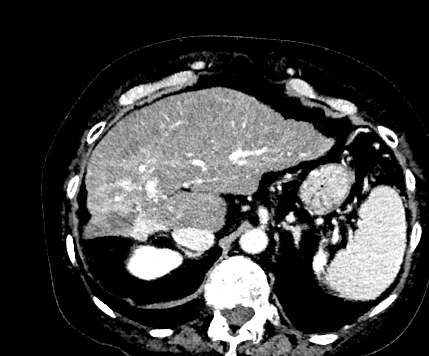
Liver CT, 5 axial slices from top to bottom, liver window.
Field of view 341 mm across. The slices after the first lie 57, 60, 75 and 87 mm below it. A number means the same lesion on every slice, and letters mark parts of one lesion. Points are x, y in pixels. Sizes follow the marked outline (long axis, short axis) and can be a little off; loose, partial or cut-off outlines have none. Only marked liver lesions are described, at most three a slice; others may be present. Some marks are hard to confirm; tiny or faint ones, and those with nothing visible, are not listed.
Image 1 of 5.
(1) This slice shows a hypoattenuating lesion in the liver. It measures about 40 HU against about 70 HU in the liver around it. Location on the image: (125, 221).
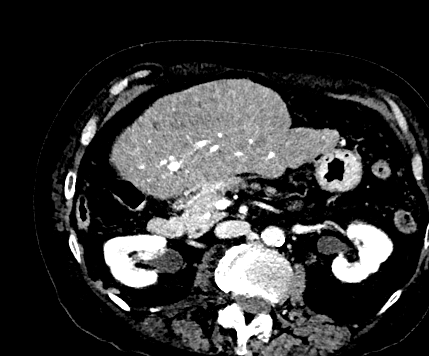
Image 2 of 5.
Two focal liver lesions are marked on this slice. (2) 6 by 4 mm hypoattenuating focal lesion in the liver, at (155, 124). (3) 4 mm hypoattenuating focal lesion in the liver, at (181, 124). At this size, both are too small to characterize.
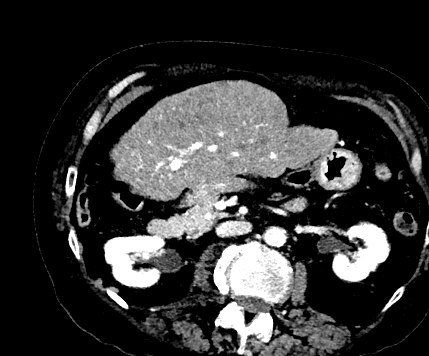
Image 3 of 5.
(3) A hypoattenuating lesion is seen in the liver; it measures about 6 mm on this slice. At this size it is too small to characterize. It lies at (180, 124).
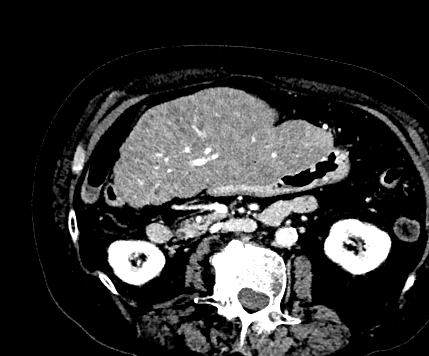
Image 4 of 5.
(4) Rounded slightly hypoattenuating lesion in the liver, about 13 by 11 mm. Its attenuation is about 40 HU; the adjacent liver is about 55 HU. Position: (174, 112).
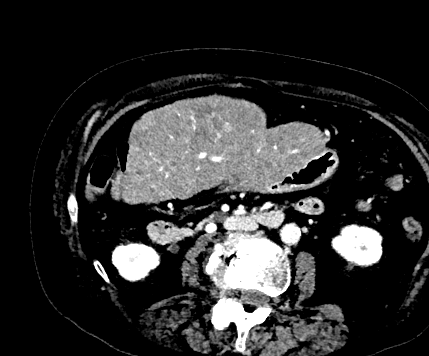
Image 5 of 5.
(5) Hypoattenuating lesion in the liver. Its attenuation is about 40 HU; the adjacent liver is about 60 HU. Location on the image: (203, 111).
IMPRESSION: These slices show five marked liver lesions.